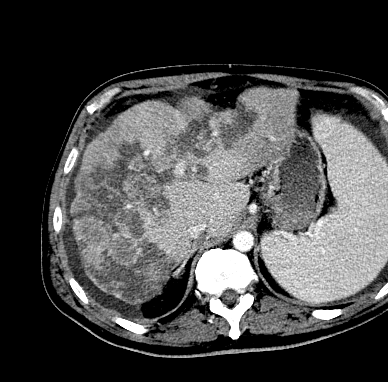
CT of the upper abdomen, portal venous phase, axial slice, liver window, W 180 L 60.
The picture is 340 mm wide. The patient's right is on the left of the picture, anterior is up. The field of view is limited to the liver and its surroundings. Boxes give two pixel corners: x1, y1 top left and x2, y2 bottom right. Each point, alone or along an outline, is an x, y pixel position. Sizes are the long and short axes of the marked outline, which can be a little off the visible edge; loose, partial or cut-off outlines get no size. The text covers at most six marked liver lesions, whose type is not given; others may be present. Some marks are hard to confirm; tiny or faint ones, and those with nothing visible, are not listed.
This slice shows three marked areas that join into one lesion outside it. (1a) Large hypoattenuating part mainly in the right lobe, at (107, 191). (1b) 86 by 39 mm poorly enhancing, hypoattenuating part mostly in the left hepatic lobe, outline 238,102 243,103 255,111 257,117 247,133 232,147 224,148 219,146 202,157 192,155 180,156 175,153 167,152 167,146 185,129 190,120 199,118 210,108 229,108. (1c) Hypoattenuating, poorly enhancing part in the liver, at (199, 171). Part 1a measures about 50 HU against about 80 HU in the liver around it. It may consist of adjoining lesions.